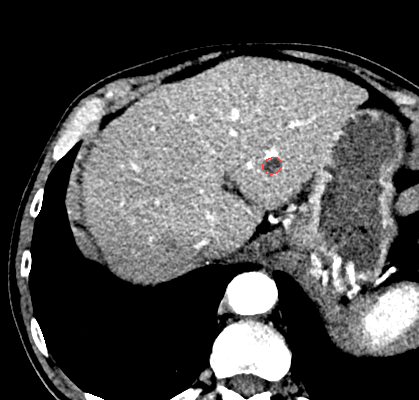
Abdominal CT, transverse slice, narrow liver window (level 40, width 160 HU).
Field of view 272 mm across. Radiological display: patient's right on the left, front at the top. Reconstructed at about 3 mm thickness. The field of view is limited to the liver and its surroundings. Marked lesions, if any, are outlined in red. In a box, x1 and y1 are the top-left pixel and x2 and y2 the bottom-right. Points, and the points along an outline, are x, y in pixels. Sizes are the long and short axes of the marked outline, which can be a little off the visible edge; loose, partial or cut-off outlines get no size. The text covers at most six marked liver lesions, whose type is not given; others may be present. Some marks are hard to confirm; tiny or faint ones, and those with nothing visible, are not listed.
There is a hypoattenuating lesion in the left lobe, measuring about 12 by 10 mm. It measures about 10 HU against about 70 HU in the liver around it. It is well defined.